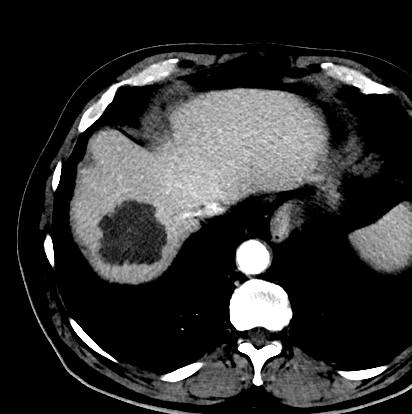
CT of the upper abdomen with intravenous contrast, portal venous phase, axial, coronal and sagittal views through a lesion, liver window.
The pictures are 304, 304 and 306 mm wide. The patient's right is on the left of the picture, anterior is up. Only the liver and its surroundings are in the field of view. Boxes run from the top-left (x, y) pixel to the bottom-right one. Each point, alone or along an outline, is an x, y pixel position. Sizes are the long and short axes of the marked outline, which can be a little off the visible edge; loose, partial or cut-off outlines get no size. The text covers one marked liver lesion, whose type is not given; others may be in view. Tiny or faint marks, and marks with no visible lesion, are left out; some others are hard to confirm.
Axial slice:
Rounded hypoattenuating lesion in the right hepatic lobe, about 55 by 52 mm. It is hypoattenuating to the liver parenchyma by about 65 HU (20 versus 85 HU). Its margin is well defined. Position: (98, 200) to (166, 265).
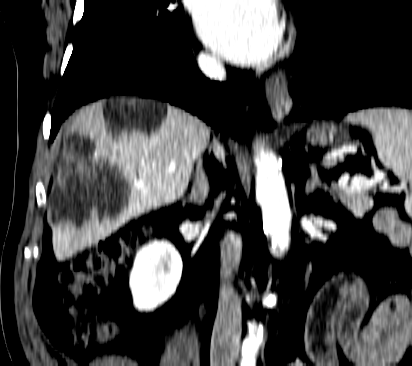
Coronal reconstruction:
49 by 33 mm. Location on the image: (101, 95) to (166, 138).
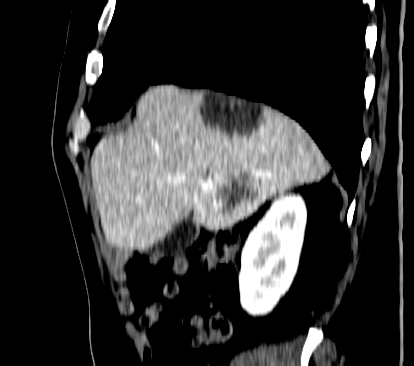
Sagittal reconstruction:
48 by 32 mm. It lies within (201, 91) to (263, 138).
Summary: The lesion has a longest axial diameter of 56 mm over all slices, spans 35 mm from top to bottom and holds about 45 mL.